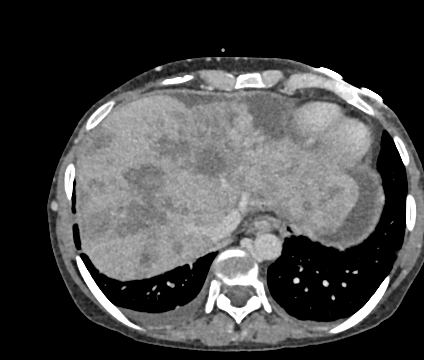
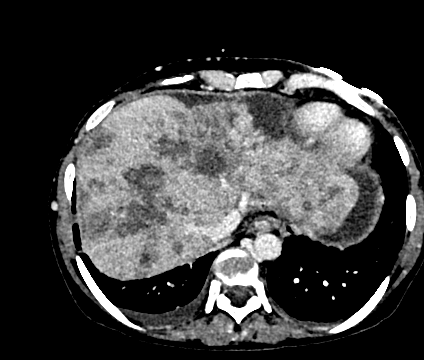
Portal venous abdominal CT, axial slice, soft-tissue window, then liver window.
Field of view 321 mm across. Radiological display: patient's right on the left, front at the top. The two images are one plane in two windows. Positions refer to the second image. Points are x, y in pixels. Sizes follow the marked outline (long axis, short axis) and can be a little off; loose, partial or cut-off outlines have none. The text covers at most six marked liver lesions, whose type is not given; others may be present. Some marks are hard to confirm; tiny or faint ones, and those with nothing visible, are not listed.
This slice shows at least ten marked areas, which belong to at least three liver lesions. (1a) Large hypoattenuating part, mainly in the left lobe, at (203, 145). (1b) Hypoattenuating part, 82 x 57 mm overall, mainly in the right lobe, at (148, 205). (2) Ovoid hypoattenuating, poorly enhancing lesion, 23 x 14 mm, in the right hepatic lobe, at (102, 138). (1c) Hypoattenuating part, in the left liver lobe, at (334, 192). (1d) Hypoattenuating part in the left hepatic lobe, at (286, 169). (1e) Oval hypoattenuating part, 15 x 11 mm, in the right liver lobe, at (96, 184). Part 1a measures about 70 HU against about 95 HU in the liver around it. It is partially enhancing, ranging from about 35 to 100 HU. Its outline is notched, as when neighboring lesions touch.